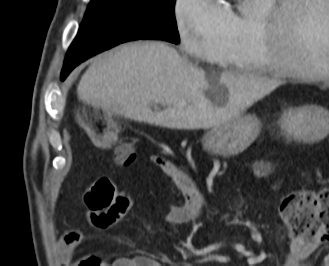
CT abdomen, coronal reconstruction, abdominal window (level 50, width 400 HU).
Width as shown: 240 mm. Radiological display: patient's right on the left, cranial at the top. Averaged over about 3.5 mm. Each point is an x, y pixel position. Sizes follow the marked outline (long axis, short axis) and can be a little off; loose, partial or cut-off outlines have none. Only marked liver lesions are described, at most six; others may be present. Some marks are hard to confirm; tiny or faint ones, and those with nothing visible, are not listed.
Findings: Oval hypoattenuating lesion mostly in the left hepatic lobe, about 3.0 x 1.8 cm. Its attenuation is about 15 HU; the adjacent liver is about 85 HU. It is well defined.
IMPRESSION: Oval hypoattenuating lesion mostly in the left hepatic lobe, up to 3.0 cm here.